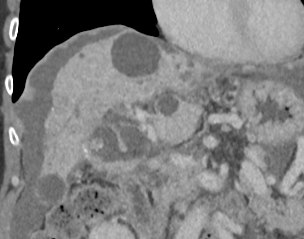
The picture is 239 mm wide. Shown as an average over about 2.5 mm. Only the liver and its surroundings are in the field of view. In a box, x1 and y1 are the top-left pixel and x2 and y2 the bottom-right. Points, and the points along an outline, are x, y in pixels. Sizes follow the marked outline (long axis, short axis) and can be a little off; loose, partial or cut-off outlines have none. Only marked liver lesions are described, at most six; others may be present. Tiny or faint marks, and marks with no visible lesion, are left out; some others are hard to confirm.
CT of the upper abdomen with intravenous contrast, portal venous phase, coronal reformatted image, soft-tissue window.
There are at least six marked areas on this plane; they are parts of at least four liver lesions. (1) 4.0 x 3.4 cm hypoattenuating lesion in the liver, outline 125,33 139,34 140,36 144,36 151,39 155,43 159,53 159,60 157,67 153,72 146,75 141,75 140,77 130,77 129,75 120,72 116,67 112,56 113,43 116,38. (2) 2.4 x 2.0 cm hypoattenuating lesion in the right liver lobe, outline 48,174 51,174 52,176 60,178 62,180 63,195 51,204 48,204 47,202 42,202 38,193 39,178 47,177. (3a) Hypoattenuating part, in the liver, at (190, 81). (3b) 2.0 x 1.8 cm rounded hypoattenuating part in the liver, outline 162,92 171,92 175,94 177,98 178,105 176,110 170,115 164,115 157,107 158,98. (3c) 0.7 cm hypoattenuating part in the liver, outline 189,60 193,62 193,67 191,68 187,65 187,62. (4) Hypoattenuating lesion, 0.5 x 0.3 cm, in the right lobe, outline 80,53 82,53 83,55 82,58 79,55. At this size, lesion 4 is too small to characterize. Lesion 1's attenuation is about 10 HU; the adjacent liver is about 90 HU. It is well defined.